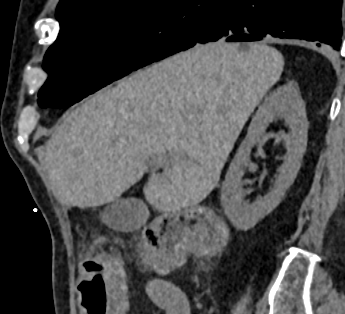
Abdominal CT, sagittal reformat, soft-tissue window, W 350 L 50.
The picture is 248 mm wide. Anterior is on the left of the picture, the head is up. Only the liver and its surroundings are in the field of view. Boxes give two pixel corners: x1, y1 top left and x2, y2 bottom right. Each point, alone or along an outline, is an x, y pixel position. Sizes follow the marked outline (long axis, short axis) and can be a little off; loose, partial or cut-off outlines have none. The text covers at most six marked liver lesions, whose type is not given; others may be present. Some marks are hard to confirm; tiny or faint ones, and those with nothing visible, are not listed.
{"findings": "An ovoid hypoattenuating lesion is seen in the right liver lobe, posteriorly; it measures about 10 x 7 mm on this plane.", "appearance": "It measures about 10 HU against about 65 HU in the liver around it.", "position": "Its bounding box is x1=237 y1=43 x2=250 y2=52.", "impression": "Ovoid hypoattenuating lesion in the right liver lobe, up to 1.0 cm here."}